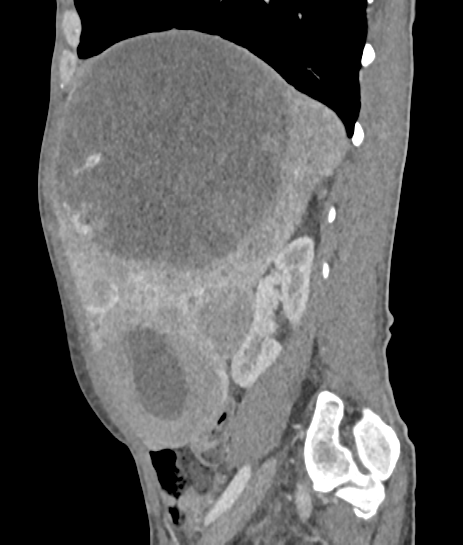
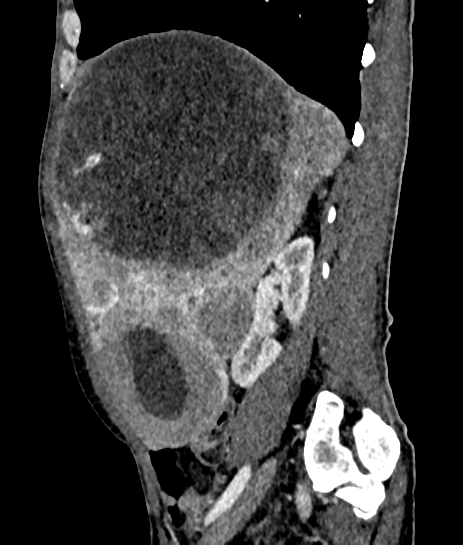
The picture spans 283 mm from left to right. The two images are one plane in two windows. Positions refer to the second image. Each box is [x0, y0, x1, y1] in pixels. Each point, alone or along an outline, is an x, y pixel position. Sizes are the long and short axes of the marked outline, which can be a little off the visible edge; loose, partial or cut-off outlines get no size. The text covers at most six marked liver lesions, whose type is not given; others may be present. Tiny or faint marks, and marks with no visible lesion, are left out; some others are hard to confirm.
Liver CT with intravenous contrast, portal venous phase, sagittal reconstruction, soft-tissue window, then liver window.
On this image: Three marked liver lesions are seen on this plane. (1) Large lobulated hypoattenuating mass in the liver, subcapsular, at (175, 140). (2) Large lobulated hypoattenuating mass in the liver, at (164, 388). (3) 42 by 34 mm hypoattenuating lesion in the right lobe, outline 229,288 243,291 248,294 252,306 252,320 248,333 240,346 229,354 219,354 212,342 199,331 197,326 197,314 199,309 215,294 220,291 228,290. Lesion 1 measures about 35 HU against about 100 HU in the liver around it. It is partially enhancing, ranging from about 15 to 75 HU. Its outline is notched, as when neighboring lesions touch.
Summary: Multiple liver lesions in both lobes. All are hypoattenuating to the liver.